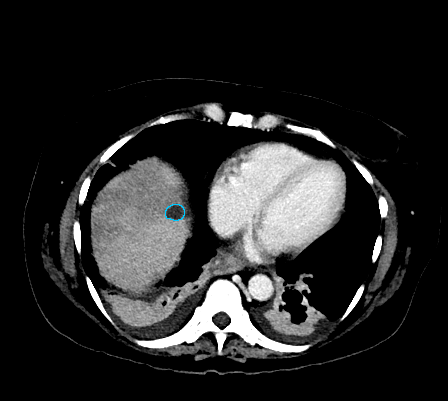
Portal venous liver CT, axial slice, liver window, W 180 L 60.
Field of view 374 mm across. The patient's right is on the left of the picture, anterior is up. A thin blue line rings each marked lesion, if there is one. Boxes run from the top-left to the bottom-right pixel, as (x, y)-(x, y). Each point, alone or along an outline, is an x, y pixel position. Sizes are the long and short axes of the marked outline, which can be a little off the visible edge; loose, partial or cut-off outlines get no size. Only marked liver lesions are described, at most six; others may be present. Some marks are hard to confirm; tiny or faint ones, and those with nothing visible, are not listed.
On this image: A hypoattenuating focal lesion is seen in the liver; it measures about 15 x 13 mm on this slice. It is hypoattenuating to the liver parenchyma by about 65 HU (5 versus 70 HU). It is well circumscribed.
Impression: Hypoattenuating focal lesion in the liver, up to 1.5 cm here.